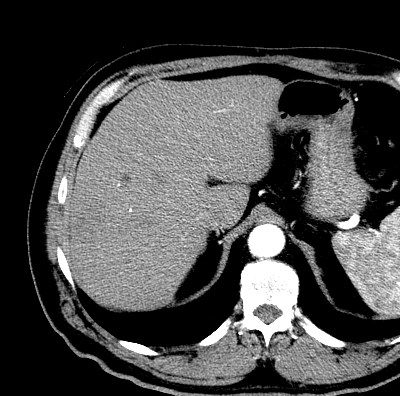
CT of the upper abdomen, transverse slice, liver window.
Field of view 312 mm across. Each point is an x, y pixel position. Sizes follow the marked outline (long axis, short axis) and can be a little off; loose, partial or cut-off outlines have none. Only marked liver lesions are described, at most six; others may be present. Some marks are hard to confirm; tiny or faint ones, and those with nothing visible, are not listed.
Findings: There is a hypoattenuating lesion in the right lobe, measuring about 7 mm. At this size it is too small to characterize. Position: (125, 178).
Summary: Hypoattenuating lesion in the right lobe, 7 mm on this slice.